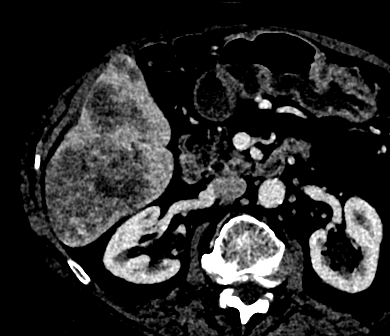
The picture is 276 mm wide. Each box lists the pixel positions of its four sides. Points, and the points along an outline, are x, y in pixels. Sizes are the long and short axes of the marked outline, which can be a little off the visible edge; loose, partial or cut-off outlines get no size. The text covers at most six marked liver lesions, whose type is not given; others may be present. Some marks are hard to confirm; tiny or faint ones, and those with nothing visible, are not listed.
Portal venous liver CT, transverse slice, narrow liver window (level 100, width 160 HU).
FINDINGS: This slice shows two marked areas that join into one lesion outside it. (1a) Lobulated hypoattenuating part in the right hepatic lobe, 113 x 73 mm overall, outline (99, 84) (111, 85) (120, 101) (132, 100) (146, 120) (143, 132) (126, 123) (108, 135) (119, 143) (135, 143) (142, 150) (149, 189) (141, 202) (115, 211) (92, 232) (80, 228) (77, 237) (61, 236) (49, 212) (47, 170) (61, 149) (98, 135) (85, 104). (1b) Hypoattenuating part, 22 x 10 mm, in the liver, outline (116, 58) (125, 59) (130, 66) (138, 70) (140, 75) (139, 77) (135, 80) (131, 80) (124, 72) (118, 71) (112, 63). Part 1a is hypoattenuating to the liver parenchyma by about 45 HU (65 versus 110 HU). It enhances only in part, measuring from about 35 to 90 HU. Its outline is notched, as when neighboring lesions touch.